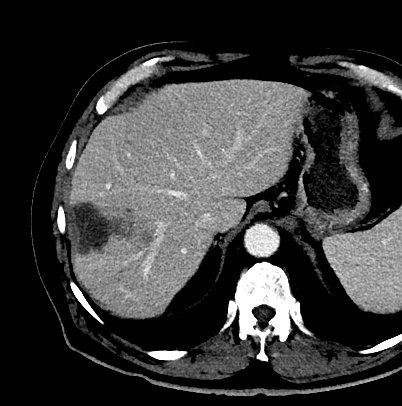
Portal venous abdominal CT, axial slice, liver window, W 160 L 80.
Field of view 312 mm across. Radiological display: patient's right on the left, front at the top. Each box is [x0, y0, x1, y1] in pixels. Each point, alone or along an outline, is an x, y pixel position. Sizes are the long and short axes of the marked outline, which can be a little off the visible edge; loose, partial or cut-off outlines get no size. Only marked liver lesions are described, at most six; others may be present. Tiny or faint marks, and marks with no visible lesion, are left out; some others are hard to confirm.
A lobulated hypoattenuating lesion is seen in the right lobe; it measures about 5.2 x 3.8 cm overall on this slice. It measures about 30 HU against about 85 HU in the liver around it. Its outline is notched, as when neighboring lesions touch. Outline: 80,203 92,204 104,216 108,218 125,217 130,221 132,225 131,234 128,237 111,236 104,246 99,250 91,250 86,253 78,252 75,249 71,235 69,224 69,211 72,206.